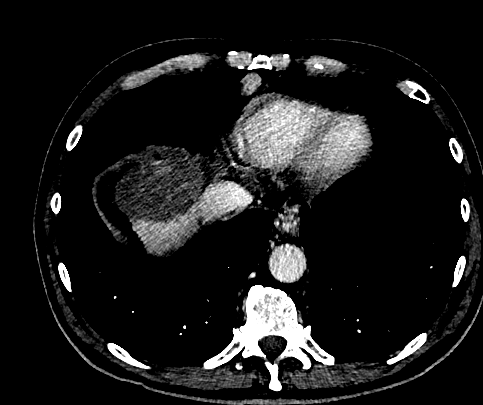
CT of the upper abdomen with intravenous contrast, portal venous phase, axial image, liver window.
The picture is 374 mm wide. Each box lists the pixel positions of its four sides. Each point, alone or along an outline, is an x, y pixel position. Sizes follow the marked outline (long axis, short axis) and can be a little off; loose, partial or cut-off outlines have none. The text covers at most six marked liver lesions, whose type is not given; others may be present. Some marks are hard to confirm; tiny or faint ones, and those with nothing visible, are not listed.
- Findings: An oval poorly enhancing, hypoattenuating mass lesion is seen mostly in the right hepatic lobe, abutting the liver capsule; it measures about 70 by 48 mm on this slice.
- Appearance: It measures about 45 HU against about 100 HU in the liver around it.
- Position: Its outline runs through (168, 152) (182, 152) (189, 155) (197, 162) (201, 175) (201, 185) (199, 192) (195, 196) (191, 206) (185, 213) (177, 214) (165, 221) (135, 220) (131, 218) (118, 204) (116, 196) (116, 188) (118, 184) (130, 171) (141, 165) (159, 163) (162, 160) (163, 156).
- Impression: Oval poorly enhancing, hypoattenuating mass lesion mostly in the right hepatic lobe, 7.0 cm on this slice.